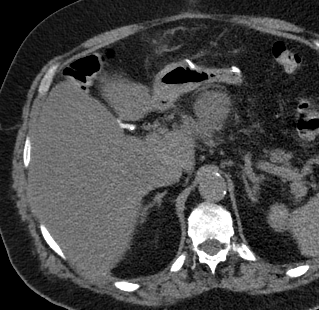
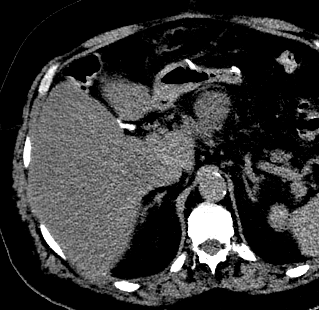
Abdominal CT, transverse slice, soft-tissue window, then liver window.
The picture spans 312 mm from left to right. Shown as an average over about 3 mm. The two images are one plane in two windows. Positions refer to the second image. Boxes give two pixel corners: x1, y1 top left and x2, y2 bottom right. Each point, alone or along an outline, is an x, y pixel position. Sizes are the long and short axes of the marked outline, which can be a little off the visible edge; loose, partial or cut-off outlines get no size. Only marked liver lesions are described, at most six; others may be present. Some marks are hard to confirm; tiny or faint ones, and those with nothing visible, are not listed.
FINDINGS: There is a lesion in the left liver lobe. Location on the image: (203, 119).
Summary: Lesion in the left liver lobe.